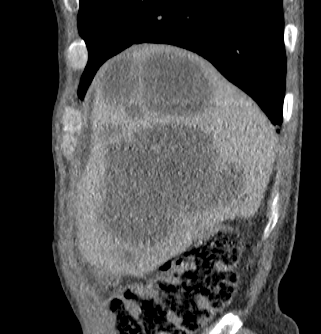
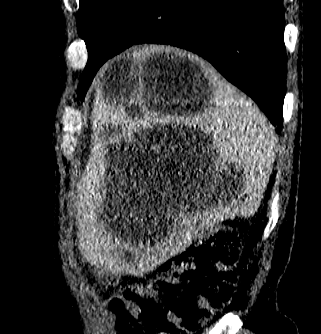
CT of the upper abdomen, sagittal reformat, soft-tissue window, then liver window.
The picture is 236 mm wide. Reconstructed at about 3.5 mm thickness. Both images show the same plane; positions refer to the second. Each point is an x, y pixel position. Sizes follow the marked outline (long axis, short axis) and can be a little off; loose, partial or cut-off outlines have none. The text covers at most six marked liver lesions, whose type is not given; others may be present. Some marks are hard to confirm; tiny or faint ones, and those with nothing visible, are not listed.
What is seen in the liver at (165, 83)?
Hypoattenuating mass lesion in the right liver lobe, about 85 by 47 mm. Its attenuation is about 30 HU; the adjacent liver is about 80 HU.
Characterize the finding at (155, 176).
Hypoattenuating mass lesion in the right lobe, about 116 by 111 mm overall. It measures about 30 HU against about 80 HU in the liver around it. It may consist of adjoining lesions.